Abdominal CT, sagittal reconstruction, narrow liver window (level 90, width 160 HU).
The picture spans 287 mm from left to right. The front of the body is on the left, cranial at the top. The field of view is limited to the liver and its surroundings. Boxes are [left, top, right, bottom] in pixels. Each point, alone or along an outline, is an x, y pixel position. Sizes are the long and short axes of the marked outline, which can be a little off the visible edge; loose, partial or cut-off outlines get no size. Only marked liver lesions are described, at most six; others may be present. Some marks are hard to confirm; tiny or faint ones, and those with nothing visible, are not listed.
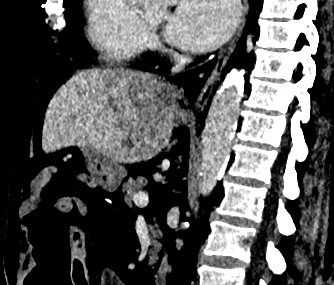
There is a slightly hypoattenuating lesion in the left liver lobe, measuring about 82 x 59 mm. It measures about 85 HU against about 100 HU in the liver around it. It lies within [104, 70, 175, 157].